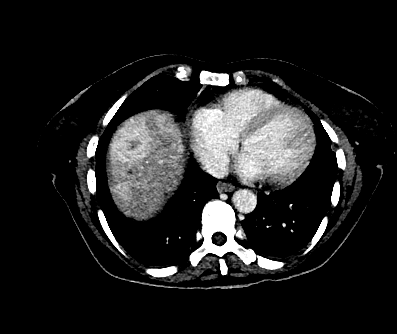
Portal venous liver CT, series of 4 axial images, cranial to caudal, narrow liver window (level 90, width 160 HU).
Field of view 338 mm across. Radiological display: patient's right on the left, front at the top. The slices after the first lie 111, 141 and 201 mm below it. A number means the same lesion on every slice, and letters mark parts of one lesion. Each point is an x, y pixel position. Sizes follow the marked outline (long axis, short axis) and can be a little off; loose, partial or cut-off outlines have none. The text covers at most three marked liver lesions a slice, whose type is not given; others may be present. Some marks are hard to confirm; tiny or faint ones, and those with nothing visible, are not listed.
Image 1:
(1) This slice shows a faintly hyperattenuating focal lesion in the right lobe. It is hyperattenuating to the liver parenchyma by about 10 HU (120 versus 110 HU). Location on the image: (132, 145).
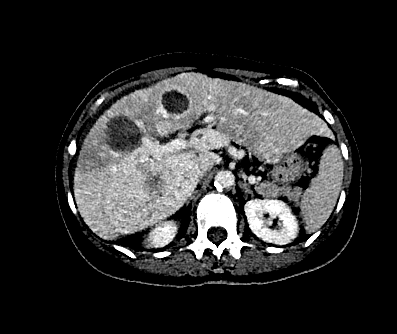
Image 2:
This slice shows three marked liver lesions. (2) Round hypoattenuating, poorly enhancing mass lesion, 3.4 x 3.1 cm, in the right lobe, at (122, 134). (3) 2.4 x 1.9 cm hypoattenuating focal lesion in the liver, at (174, 102). (4) Round hypoattenuating lesion, 1.7 x 1.5 cm, in the right liver lobe, at (154, 183). Lesion 2 measures about 45 HU against about 105 HU in the liver around it. It is well defined.
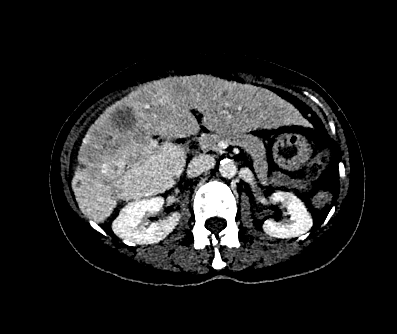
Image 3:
Three marked liver lesions are seen on this slice. (5) 2.2 x 2.0 cm hypoattenuating lesion in the right lobe, toward the front, at (122, 118). (6) Hypoattenuating focal lesion, 0.4 cm, in the right liver lobe, at (81, 166). (7) 0.3 cm hypoattenuating lesion in the right liver lobe, at (78, 183). At this size, lesions 6 and 7 are too small to characterize. Lesion 5's attenuation is about 65 HU; the adjacent liver is about 100 HU.
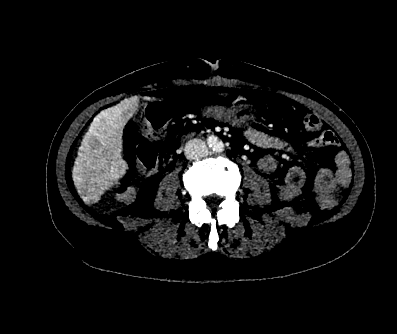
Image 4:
(8) A faintly hyperattenuating lesion is seen in the right hepatic lobe, anteriorly. Its attenuation is about 120 HU; the adjacent liver is about 105 HU. Location on the image: (110, 119).
Impression: More than 15 liver lesions are marked in the scan. The largest by volume is 3.2 x 3.5 x 4.5 cm in extent (transverse x anteroposterior x craniocaudal), about 26 mL.